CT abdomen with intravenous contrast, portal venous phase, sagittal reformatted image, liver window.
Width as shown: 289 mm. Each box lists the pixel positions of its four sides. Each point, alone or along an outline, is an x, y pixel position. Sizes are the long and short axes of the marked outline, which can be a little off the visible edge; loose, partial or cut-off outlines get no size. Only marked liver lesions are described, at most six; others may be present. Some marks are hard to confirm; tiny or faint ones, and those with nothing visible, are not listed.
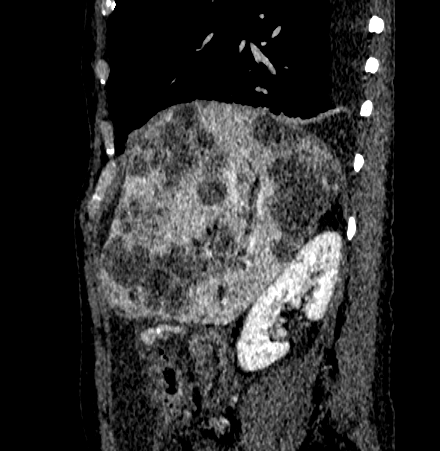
This plane shows two marked areas that join into one lesion outside it. (1a) Large hypoattenuating part in the liver, at (165, 282). (1b) Lobulated hypoattenuating part, 99 x 52 mm overall, in the right liver lobe, outline (260, 114) (270, 114) (266, 125) (278, 130) (298, 123) (303, 131) (301, 147) (320, 160) (331, 160) (342, 172) (343, 186) (333, 205) (285, 263) (276, 260) (271, 250) (279, 232) (265, 211) (264, 200) (269, 189) (267, 169) (276, 154) (253, 135) (252, 123). Part 1a is hypoattenuating to the liver parenchyma by about 50 HU (65 versus 115 HU). It enhances only in part, measuring from about 35 to 110 HU. It may consist of adjoining lesions.